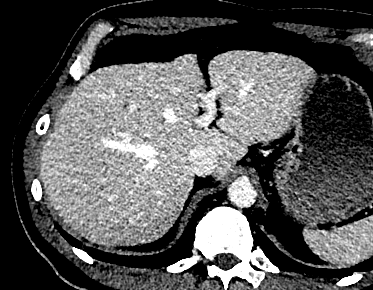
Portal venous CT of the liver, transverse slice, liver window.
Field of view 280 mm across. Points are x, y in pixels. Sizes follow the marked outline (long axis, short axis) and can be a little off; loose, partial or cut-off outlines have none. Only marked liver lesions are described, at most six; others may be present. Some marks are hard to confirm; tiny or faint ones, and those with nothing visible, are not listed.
- Findings: Hypoattenuating focal lesion in the right lobe, about 3 mm. At this size it is too small to characterize.
- Position: (125, 105).
- Impression: Hypoattenuating focal lesion in the right lobe, 3 mm on this slice.